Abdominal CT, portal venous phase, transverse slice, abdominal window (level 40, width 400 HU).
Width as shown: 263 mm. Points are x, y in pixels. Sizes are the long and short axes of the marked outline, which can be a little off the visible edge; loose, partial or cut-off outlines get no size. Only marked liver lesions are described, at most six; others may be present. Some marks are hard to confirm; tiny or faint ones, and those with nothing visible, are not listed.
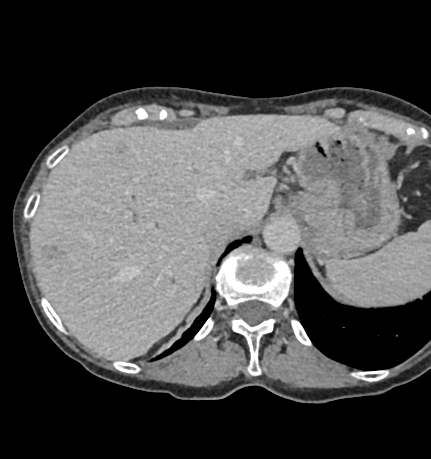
Two marked liver lesions are seen on this slice. (1) Hypoattenuating focal lesion, in the right hepatic lobe, at (53, 251). This slice passes near its upper end. (2) Hypoattenuating lesion, in the right liver lobe, at (119, 150). It is larger on the slices above. Lesion 1 is hypoattenuating to the liver parenchyma by about 20 HU (75 versus 95 HU).